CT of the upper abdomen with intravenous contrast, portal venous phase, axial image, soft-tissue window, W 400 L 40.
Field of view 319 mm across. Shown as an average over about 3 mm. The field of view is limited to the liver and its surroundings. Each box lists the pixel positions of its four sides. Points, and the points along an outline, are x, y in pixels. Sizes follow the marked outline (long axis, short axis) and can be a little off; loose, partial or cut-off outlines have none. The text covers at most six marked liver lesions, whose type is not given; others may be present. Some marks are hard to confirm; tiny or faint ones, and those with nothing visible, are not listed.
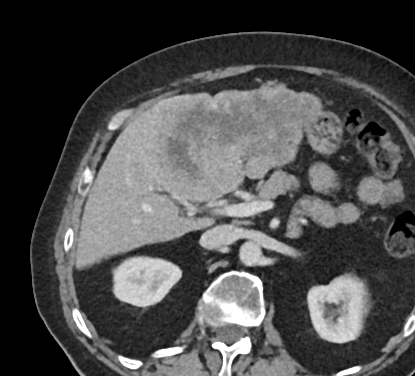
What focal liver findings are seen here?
There is a large hypoattenuating lesion mainly in the left lobe.
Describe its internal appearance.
It is hypoattenuating to the liver parenchyma by about 40 HU (55 versus 95 HU). It enhances only in part, measuring from about 30 to 85 HU. It may consist of adjoining lesions.
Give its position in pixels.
Location on the image: (269, 124).